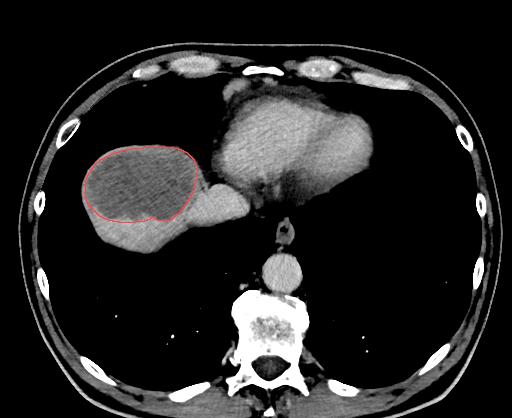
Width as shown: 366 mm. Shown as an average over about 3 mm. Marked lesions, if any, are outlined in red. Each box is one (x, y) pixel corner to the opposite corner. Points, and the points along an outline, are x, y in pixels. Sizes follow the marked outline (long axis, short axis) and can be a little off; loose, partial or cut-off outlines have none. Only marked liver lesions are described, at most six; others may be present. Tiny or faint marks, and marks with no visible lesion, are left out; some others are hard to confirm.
CT abdomen with intravenous contrast, portal venous phase, axial slice, liver window, W 200 L 80.
Findings: There is a hypoattenuating, poorly enhancing lesion mainly in the right lobe, subcapsular, measuring about 8.2 x 5.3 cm. It measures about 60 HU against about 105 HU in the liver around it.
Summary: Hypoattenuating, poorly enhancing lesion, 8.2 cm, mainly in the right lobe.